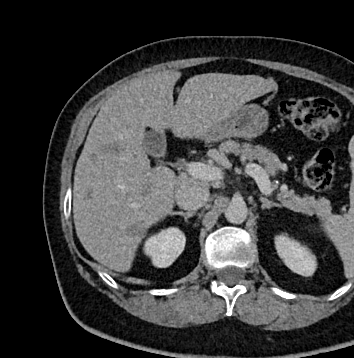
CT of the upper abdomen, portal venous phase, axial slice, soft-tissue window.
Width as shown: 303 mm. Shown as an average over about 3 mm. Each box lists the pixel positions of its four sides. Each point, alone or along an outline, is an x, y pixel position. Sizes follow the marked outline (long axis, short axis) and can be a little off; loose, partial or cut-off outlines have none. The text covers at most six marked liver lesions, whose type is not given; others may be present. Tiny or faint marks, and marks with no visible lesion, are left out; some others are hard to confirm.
On this image: This slice shows four marked liver lesions. (1) Oval poorly enhancing, hypoattenuating lesion, 19 x 10 mm, in the right lobe, outline (115, 142) (121, 147) (121, 150) (119, 153) (117, 154) (108, 152) (103, 153) (100, 151) (101, 145) (111, 144). (2) 14 x 10 mm ovoid hypoattenuating, poorly enhancing lesion in the right lobe, posteriorly, outline (134, 224) (138, 225) (141, 230) (134, 235) (128, 234) (126, 231) (126, 228). (3) Oval hypoattenuating focal lesion, 12 x 7 mm, in the right liver lobe, outline (148, 182) (151, 183) (152, 186) (146, 194) (143, 194) (142, 193) (143, 187). (4) Hypoattenuating focal lesion, 8 x 6 mm, in the right liver lobe, within left=85, top=190, right=91, bottom=197. Lesion 4 is too small to characterize. Lesion 1 is hypoattenuating to the liver parenchyma by about 30 HU (50 versus 80 HU).
Conclusion: Multiple liver lesions in the right lobe, up to 1.9 cm here. All are hypoattenuating to the liver.